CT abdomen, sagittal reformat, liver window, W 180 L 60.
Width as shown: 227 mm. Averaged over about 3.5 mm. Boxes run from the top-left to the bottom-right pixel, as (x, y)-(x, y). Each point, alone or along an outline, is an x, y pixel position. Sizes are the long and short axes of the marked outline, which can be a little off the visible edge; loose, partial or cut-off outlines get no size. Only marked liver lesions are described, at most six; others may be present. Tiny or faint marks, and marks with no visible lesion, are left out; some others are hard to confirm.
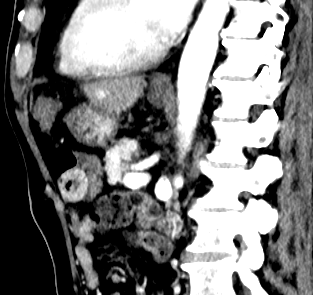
FINDINGS: This plane shows an ovoid hyperattenuating focal lesion in the left liver lobe, about 10 x 6 mm. Outline: (93, 91) (105, 91) (106, 97) (94, 97).
Impression: Ovoid hyperattenuating focal lesion in the left liver lobe, 1.0 cm on this plane.